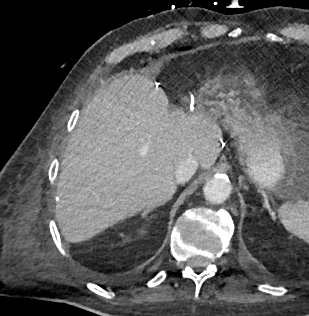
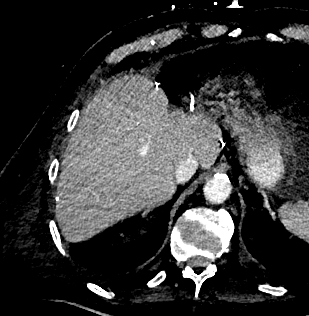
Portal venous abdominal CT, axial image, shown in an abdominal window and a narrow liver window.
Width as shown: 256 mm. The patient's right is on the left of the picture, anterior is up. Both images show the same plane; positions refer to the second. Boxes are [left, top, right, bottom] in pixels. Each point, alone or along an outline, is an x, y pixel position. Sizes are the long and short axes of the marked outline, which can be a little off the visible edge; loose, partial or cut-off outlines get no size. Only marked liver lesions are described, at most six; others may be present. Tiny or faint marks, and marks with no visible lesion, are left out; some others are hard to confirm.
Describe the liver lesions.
No focal liver lesion is marked on this slice.